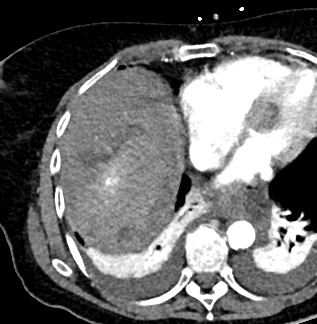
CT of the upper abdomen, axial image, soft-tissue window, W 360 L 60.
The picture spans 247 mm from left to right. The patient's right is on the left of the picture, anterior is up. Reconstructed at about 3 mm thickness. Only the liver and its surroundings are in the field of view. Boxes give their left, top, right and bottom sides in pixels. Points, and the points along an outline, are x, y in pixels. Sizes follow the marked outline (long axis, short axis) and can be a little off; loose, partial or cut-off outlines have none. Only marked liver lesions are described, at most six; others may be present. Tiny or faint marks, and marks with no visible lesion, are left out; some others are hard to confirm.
There is a large heterogeneous lesion mostly in the right hepatic lobe. Its attenuation is heterogeneous, from about 35 to 130 HU. Position: (123, 194).